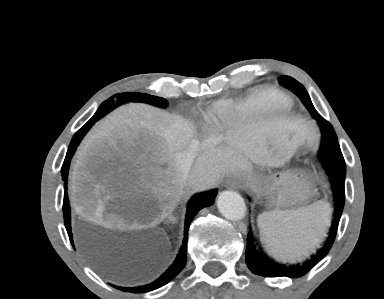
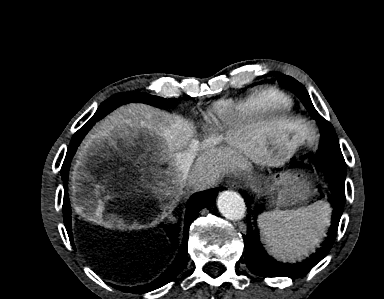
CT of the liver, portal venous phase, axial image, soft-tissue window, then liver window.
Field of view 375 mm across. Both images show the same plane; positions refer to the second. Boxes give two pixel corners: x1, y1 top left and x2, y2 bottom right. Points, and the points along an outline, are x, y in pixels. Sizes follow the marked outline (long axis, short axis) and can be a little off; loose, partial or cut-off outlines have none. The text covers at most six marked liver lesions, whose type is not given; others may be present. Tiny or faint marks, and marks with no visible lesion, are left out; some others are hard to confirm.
There are at least three marked areas on this slice; they are parts of at least two liver lesions. (1) 126 by 98 mm hypoattenuating lesion mainly in the right lobe, within x1=75 y1=114 x2=181 y2=225. (2a) Faintly hypoattenuating part in the left lobe, at (274, 145). This slice passes near its upper end. (2b) Hypoattenuating part in the left hepatic lobe, at (289, 136). It is larger on the slices below. Lesion 1's attenuation is about 50 HU; the adjacent liver is about 95 HU. It is partially enhancing, ranging from about 15 to 85 HU.